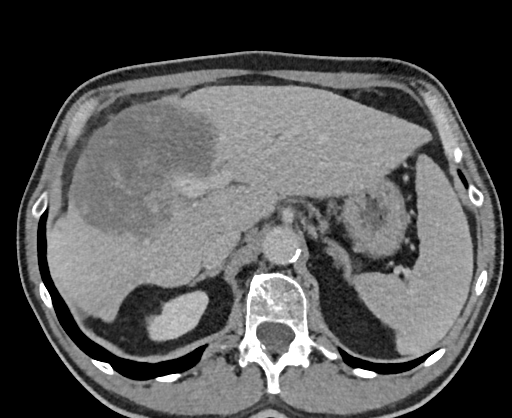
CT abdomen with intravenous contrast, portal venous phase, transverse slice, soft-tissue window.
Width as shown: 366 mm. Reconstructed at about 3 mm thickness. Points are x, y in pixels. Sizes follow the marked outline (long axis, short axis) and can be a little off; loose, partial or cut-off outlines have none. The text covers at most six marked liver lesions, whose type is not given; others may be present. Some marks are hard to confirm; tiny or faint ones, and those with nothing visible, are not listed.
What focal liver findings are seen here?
A hypoattenuating, poorly enhancing mass lesion is seen mostly in the right hepatic lobe, abutting the liver capsule; it measures about 115 by 81 mm on this slice.
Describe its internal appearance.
It measures about 40 HU against about 95 HU in the liver around it.